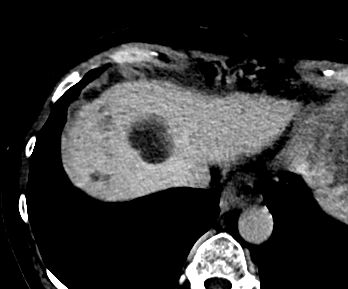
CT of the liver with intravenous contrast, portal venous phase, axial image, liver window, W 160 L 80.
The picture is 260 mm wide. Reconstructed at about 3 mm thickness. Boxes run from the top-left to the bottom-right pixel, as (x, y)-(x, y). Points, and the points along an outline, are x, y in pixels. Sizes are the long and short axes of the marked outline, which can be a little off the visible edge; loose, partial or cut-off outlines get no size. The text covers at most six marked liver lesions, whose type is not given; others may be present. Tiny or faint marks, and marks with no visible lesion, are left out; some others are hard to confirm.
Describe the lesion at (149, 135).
Rounded hypoattenuating lesion in the liver, about 37 x 31 mm. It measures about 30 HU against about 105 HU in the liver around it.
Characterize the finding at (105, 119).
Oval hypoattenuating focal lesion in the right lobe, about 17 x 10 mm. It measures about 75 HU against about 95 HU in the liver around it.
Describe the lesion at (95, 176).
Hypoattenuating focal lesion in the right lobe.